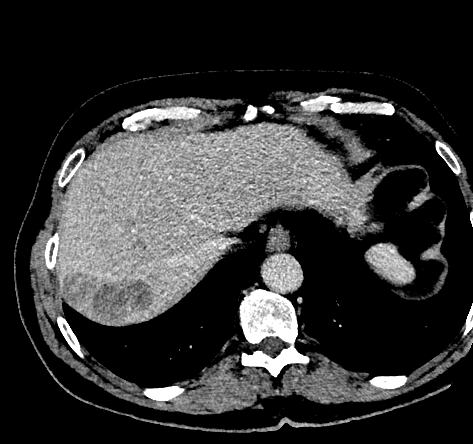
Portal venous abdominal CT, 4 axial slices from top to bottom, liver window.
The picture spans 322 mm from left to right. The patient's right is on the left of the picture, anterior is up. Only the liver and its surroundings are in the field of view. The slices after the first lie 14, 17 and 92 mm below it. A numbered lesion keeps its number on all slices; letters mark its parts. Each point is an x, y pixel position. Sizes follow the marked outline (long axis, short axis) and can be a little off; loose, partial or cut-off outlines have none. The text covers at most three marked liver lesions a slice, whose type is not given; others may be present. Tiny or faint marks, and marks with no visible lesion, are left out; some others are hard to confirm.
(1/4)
(1) This slice shows a lobulated hypoattenuating lesion in the right liver lobe, about 62 by 26 mm overall. It measures about 55 HU against about 85 HU in the liver around it. Its outline is notched, as when neighboring lesions touch.
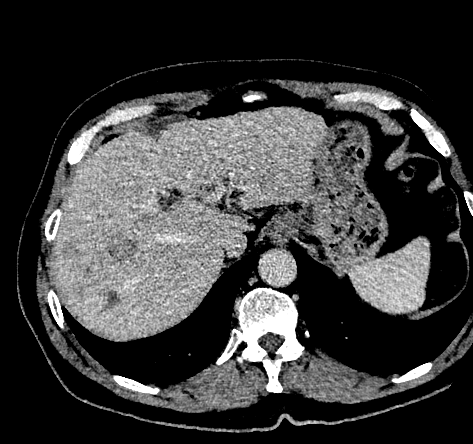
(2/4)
This slice shows three marked liver lesions. (2) Hypoattenuating focal lesion, 21 by 20 mm, in the right hepatic lobe, at (122, 247). (1) Rounded hypoattenuating lesion in the right hepatic lobe, toward the back, at (112, 298). This slice passes near its lower end. (3) Slightly hypoattenuating focal lesion in the right lobe, at (69, 250). Lesion 2 measures about 60 HU against about 80 HU in the liver around it.
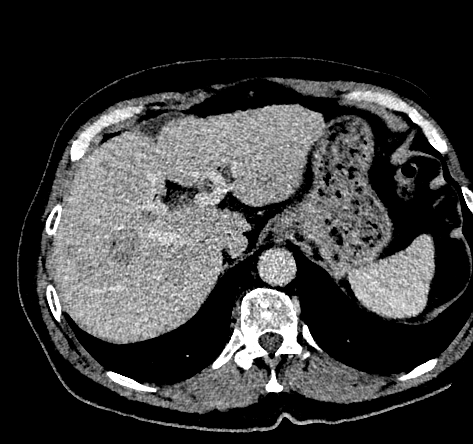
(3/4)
This slice shows at least two marked liver lesions. (2) Mildly hypoattenuating lesion, 23 by 21 mm, in the right lobe, at (122, 247). (4) Hypoattenuating lesion in the right liver lobe, toward the front, at (104, 164). Lesion 2 measures about 65 HU against about 80 HU in the liver around it.
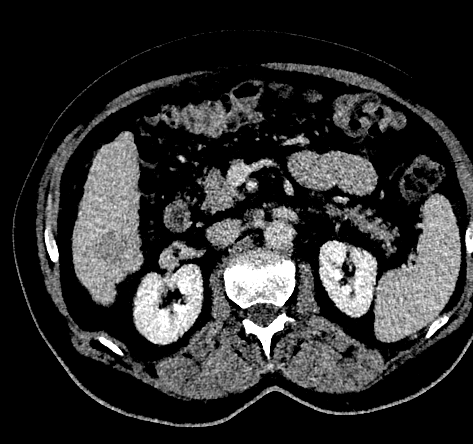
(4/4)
(5) This slice shows a round hypoattenuating focal lesion in the right lobe, about 24 by 22 mm. It measures about 65 HU against about 85 HU in the liver around it.
Conclusion: These slices show five marked liver lesions in the right lobe. The largest spans 61 mm transverse, 33 mm anteroposterior and 27 mm craniocaudal, volume about 21 mL.